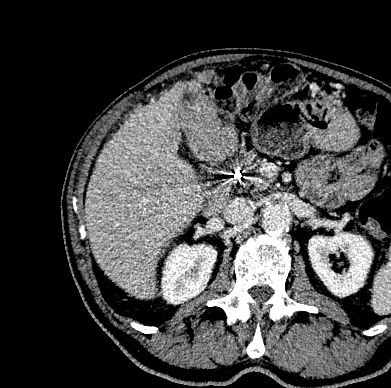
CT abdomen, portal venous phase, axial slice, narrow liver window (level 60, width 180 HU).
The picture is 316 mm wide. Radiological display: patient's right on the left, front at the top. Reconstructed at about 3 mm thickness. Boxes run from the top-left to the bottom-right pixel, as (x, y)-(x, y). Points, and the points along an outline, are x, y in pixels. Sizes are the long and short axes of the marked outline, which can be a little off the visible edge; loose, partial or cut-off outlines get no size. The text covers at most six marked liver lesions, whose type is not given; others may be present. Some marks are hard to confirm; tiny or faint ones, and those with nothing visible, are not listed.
- Findings: There is a mass in the liver.
- Position: (206, 129).
- Impression: Mass in the liver on this slice.